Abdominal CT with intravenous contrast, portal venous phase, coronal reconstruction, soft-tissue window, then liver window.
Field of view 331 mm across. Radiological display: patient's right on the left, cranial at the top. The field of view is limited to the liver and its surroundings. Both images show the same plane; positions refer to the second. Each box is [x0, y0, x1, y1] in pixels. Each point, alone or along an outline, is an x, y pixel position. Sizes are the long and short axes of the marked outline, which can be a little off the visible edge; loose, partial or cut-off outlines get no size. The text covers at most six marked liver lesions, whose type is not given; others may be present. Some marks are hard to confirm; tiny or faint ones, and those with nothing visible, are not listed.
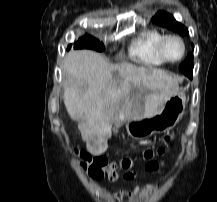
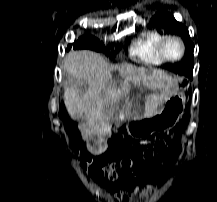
This plane shows at least six marked areas, which belong to at least four liver lesions. (1a) Large lobulated hypoattenuating part, mainly in the left lobe, at (131, 103). (1b) 40 x 33 mm hypoattenuating part in the liver, subcapsular, outline 91,133 96,133 99,135 101,135 102,134 109,134 108,138 106,139 105,145 101,147 97,152 97,153 92,153 92,152 88,149 87,142 84,138 85,135 87,134 90,134. (2) Lobulated hypoattenuating mass lesion, in the liver, at (80, 86). (1c) Hypoattenuating part, in the liver, at (79, 117). (3) 15 x 14 mm round hypoattenuating lesion in the left liver lobe, outline 145,68 150,68 150,69 152,71 152,74 151,75 145,75 144,74 144,70. (4) Hypoattenuating lesion, 8 mm, in the left liver lobe, outline 159,105 162,105 162,107 160,109 158,108 158,106. Lesion 4 is too small to characterize. Part 1a is hypoattenuating to the liver parenchyma by about 30 HU (65 versus 95 HU). It is partially enhancing, ranging from about 30 to 90 HU. Its outline is notched, as when neighboring lesions touch.